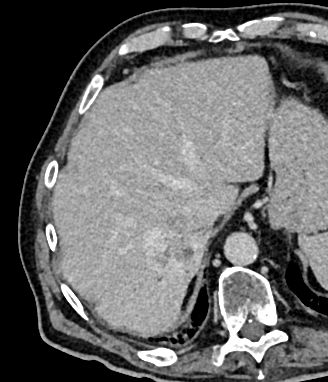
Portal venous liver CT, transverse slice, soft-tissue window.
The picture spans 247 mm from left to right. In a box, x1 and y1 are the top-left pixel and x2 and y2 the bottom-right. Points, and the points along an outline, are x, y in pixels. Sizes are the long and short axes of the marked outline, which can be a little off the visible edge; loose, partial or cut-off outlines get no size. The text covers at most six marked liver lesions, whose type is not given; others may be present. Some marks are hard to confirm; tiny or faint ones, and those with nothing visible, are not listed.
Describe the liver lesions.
A hypoattenuating lesion is seen mainly in the right lobe. It is larger on the slices below.
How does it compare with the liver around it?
It is hypoattenuating to the liver parenchyma by about 25 HU (85 versus 110 HU). It enhances only in part, measuring from about 35 to 110 HU. It may consist of adjoining lesions.
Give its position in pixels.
Location on the image: (177, 250).